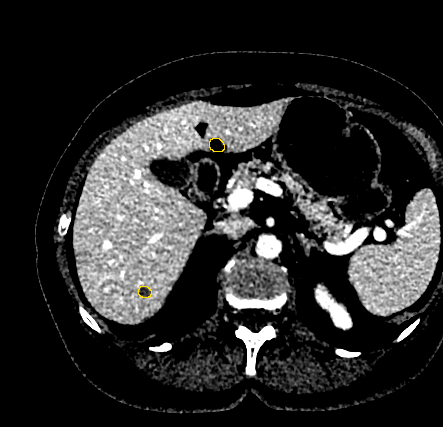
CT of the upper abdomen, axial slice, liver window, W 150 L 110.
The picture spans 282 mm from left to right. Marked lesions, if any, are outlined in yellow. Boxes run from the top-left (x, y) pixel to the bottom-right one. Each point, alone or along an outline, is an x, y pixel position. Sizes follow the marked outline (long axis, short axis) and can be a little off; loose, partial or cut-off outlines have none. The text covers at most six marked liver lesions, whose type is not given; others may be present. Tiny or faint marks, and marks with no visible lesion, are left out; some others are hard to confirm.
Two marked liver lesions are seen on this slice. (1) Hypoattenuating focal lesion, 10 x 8 mm, in the liver, abutting the liver capsule, at (215, 144). (2) 8 x 6 mm hypoattenuating lesion in the right lobe, posteriorly, at (144, 291). Lesion 1 is well defined.